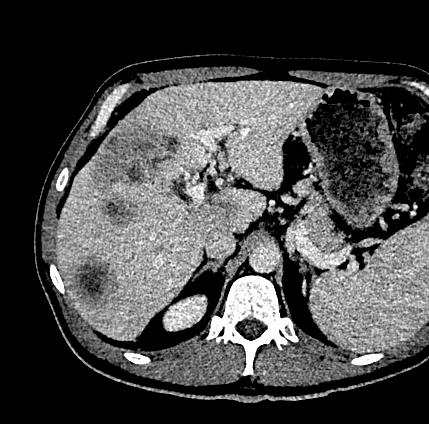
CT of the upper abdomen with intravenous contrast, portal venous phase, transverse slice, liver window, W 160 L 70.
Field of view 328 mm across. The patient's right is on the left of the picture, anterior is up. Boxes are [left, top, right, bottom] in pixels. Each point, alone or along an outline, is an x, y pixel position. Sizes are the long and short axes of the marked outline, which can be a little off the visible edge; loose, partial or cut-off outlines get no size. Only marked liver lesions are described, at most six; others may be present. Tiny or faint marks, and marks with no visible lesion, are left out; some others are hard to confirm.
This slice shows four marked areas, which belong to two liver lesions. (1a) Hypoattenuating part, 71 by 48 mm, mostly in the right hepatic lobe, within [93, 122, 179, 184]. (2) Hypoattenuating, poorly enhancing mass lesion in the right lobe, toward the back, at (93, 282). (1b) Mildly hypoattenuating part, in the liver, at (220, 210). (1c) Oval hypoattenuating, poorly enhancing part, 26 by 19 mm, in the right lobe, within [103, 199, 135, 223]. Part 1a measures about 65 HU against about 90 HU in the liver around it.